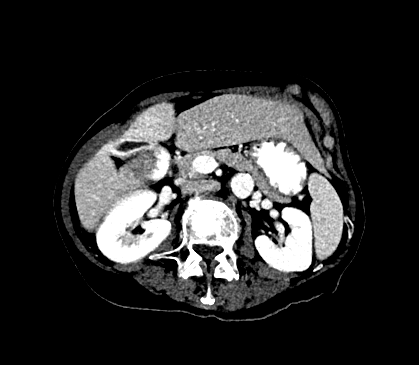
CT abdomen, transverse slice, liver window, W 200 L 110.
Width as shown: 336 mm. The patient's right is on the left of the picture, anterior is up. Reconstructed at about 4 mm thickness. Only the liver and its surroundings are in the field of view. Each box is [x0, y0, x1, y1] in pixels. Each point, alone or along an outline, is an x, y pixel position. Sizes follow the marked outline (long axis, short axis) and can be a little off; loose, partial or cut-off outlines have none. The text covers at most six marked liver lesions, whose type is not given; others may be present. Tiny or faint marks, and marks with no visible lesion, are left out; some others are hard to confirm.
Description: There is a hypoattenuating focal lesion in the right hepatic lobe. This slice passes near its lower end. Its attenuation is about 110 HU; the adjacent liver is about 135 HU. Position: (142, 165).
IMPRESSION: Hypoattenuating focal lesion in the right hepatic lobe.